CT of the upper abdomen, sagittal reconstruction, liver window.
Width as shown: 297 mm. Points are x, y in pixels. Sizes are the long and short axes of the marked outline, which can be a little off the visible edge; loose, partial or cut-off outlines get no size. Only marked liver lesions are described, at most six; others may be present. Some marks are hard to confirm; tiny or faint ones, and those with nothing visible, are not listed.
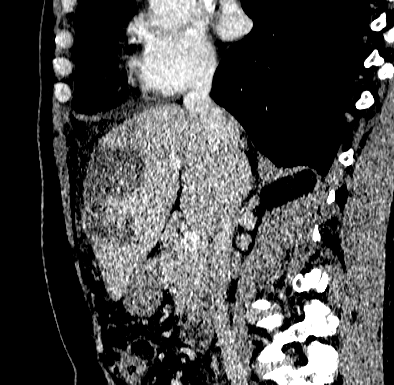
- Findings: This plane shows a hypoattenuating lesion in the left lobe, about 78 by 46 mm overall.
- Appearance: Its attenuation is about 40 HU; the adjacent liver is about 80 HU. Its outline is notched, as when neighboring lesions touch.
- Impression: Hypoattenuating lesion in the left lobe, 7.8 cm on this plane.